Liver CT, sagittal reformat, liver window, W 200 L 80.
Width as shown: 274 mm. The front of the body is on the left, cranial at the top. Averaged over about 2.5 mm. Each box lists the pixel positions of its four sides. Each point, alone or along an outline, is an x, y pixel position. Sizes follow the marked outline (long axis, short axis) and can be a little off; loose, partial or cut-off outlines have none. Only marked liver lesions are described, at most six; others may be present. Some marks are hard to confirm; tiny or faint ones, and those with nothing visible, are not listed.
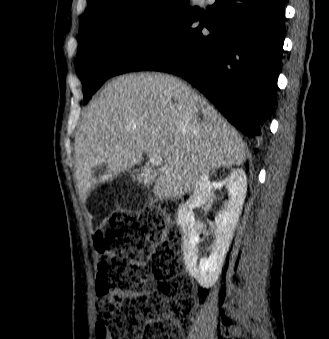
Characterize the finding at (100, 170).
Hypoattenuating focal lesion in the liver, about 1.5 x 1.2 cm. Its attenuation is about 45 HU; the adjacent liver is about 95 HU.
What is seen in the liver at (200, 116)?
Hypoattenuating lesion in the liver. This plane passes near its edge.